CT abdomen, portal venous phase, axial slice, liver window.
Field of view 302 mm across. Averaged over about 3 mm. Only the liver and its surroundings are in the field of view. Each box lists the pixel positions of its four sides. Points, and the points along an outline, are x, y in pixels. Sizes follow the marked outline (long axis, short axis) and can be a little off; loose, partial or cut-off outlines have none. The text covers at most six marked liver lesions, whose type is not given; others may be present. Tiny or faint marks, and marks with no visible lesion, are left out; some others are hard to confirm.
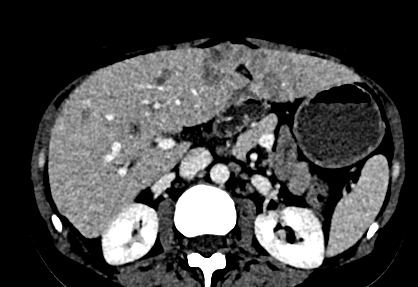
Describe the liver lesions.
Five focal liver lesions are marked on this slice. (1) Lobulated mildly hypoattenuating lesion, in the left liver lobe, abutting the liver capsule, at (217, 60). (2) Oval slightly hypoattenuating focal lesion, 1.7 x 1.2 cm, in the left hepatic lobe, outline (268, 74) (275, 75) (279, 81) (279, 88) (275, 96) (271, 96) (267, 92) (263, 84) (263, 79). (3) Hypoattenuating focal lesion, 1.4 x 0.7 cm, in the liver, outline (164, 69) (169, 70) (169, 75) (162, 84) (157, 84) (155, 80). (4) Hypoattenuating lesion, 0.9 cm, in the liver, outline (134, 123) (137, 124) (140, 129) (137, 134) (133, 134) (130, 129) (130, 125). (5) Hypoattenuating focal lesion, 0.6 cm, in the right hepatic lobe, outline (84, 110) (87, 110) (89, 112) (86, 117) (82, 115) (82, 112). Lesion 5 is too small to characterize.
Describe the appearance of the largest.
Lesion 1 measures about 80 HU against about 95 HU in the liver around it. Its outline is notched, as when neighboring lesions touch.